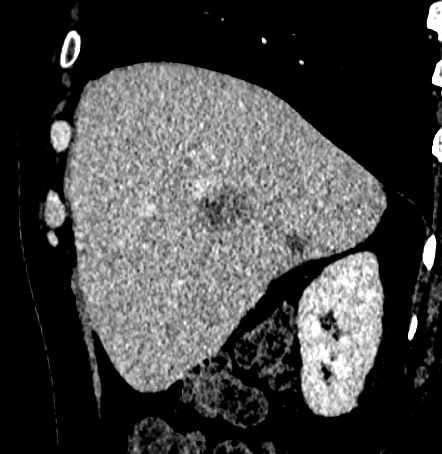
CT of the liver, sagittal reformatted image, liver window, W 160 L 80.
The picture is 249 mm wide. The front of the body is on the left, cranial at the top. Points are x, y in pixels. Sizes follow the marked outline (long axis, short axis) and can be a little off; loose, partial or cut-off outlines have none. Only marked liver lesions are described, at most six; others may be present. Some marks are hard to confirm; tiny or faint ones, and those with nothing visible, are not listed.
- Findings: This plane shows two marked liver lesions. (1) Hypoattenuating mass in the right liver lobe, at (221, 208). Only its margin lies in this plane. (2) 13 x 11 mm hypoattenuating focal lesion in the right liver lobe, posteriorly, at (296, 244).
- Appearance: Lesion 1 is hypoattenuating to the liver parenchyma by about 30 HU (65 versus 95 HU). It is heterogeneous, ranging from about 35 to 90 HU.
- Impression: Two liver lesions in the right lobe on this plane.